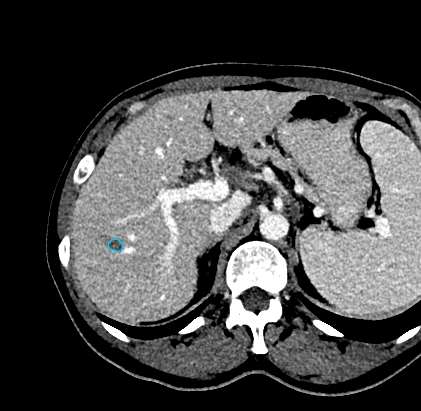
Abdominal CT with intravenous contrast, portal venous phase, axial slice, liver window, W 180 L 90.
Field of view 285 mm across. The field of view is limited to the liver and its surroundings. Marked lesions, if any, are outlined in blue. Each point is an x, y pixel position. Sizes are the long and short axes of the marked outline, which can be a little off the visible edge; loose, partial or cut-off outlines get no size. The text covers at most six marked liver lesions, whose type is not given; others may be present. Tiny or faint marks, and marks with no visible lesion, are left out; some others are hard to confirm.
Description: There is a hypoattenuating lesion in the right hepatic lobe, measuring about 9 x 7 mm. At this size it is too small to characterize.
Impression: Hypoattenuating lesion, 9 mm, in the right hepatic lobe.